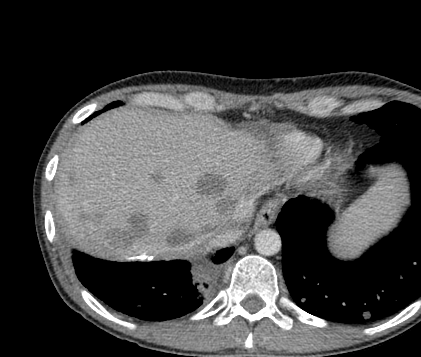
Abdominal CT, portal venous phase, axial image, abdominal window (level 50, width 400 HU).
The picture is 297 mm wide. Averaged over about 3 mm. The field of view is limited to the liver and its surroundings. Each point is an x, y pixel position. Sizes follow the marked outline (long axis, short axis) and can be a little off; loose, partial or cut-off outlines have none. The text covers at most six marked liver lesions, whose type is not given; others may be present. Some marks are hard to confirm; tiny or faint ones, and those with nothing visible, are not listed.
{"findings": "At least five marked liver lesions are seen on this slice. (1) Poorly enhancing, hypoattenuating lesion, 3.6 x 2.0 cm overall, in the liver, at (213, 185). (2) Lobulated hypoattenuating, poorly enhancing mass, 3.3 x 1.8 cm overall, in the liver, at (138, 226). (3) 1.9 x 1.3 cm hypoattenuating, poorly enhancing lesion in the liver, at (177, 237). (4) Hypoattenuating lesion, 0.9 cm, in the liver, at (156, 177). (5) Hypoattenuating focal lesion, in the liver, at (72, 178). It is larger on the slices below.", "appearance": "Lesion 1's attenuation is about 45 HU; the adjacent liver is about 90 HU. Its outline is notched, as when neighboring lesions touch.", "impression": "Multiple liver lesions, up to 3.6 cm here. All are hypoattenuating to the liver."}